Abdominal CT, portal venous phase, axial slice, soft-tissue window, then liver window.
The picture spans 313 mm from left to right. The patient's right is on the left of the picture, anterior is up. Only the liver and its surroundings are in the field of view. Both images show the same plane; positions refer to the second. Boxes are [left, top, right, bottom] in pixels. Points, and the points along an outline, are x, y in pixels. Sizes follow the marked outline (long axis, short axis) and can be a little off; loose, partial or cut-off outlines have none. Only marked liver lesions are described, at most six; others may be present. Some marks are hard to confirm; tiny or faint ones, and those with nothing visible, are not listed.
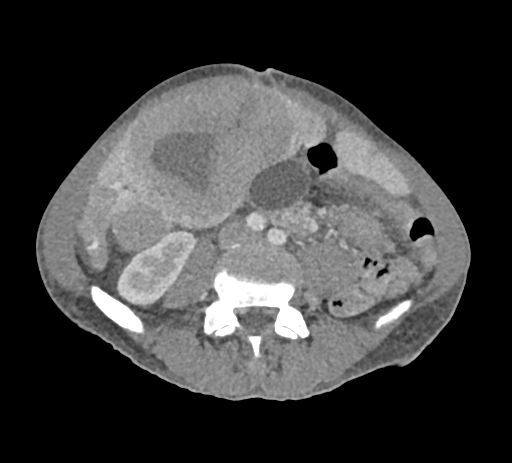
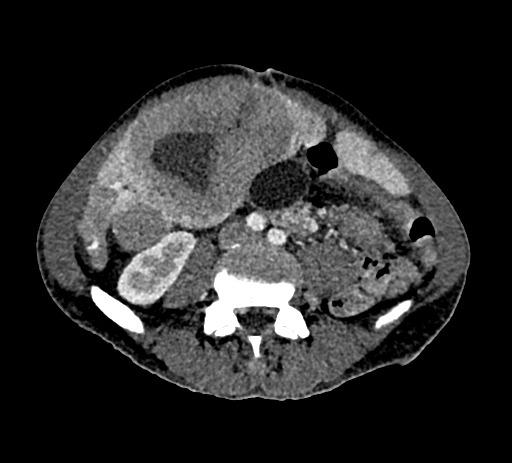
- Findings: There are three marked areas on this slice; they are parts of two liver lesions. (1) Hypoattenuating lesion, 99 by 76 mm, in the liver, within [133, 88, 293, 219]. (2a) Hypoattenuating part, in the right liver lobe, at (137, 226). This slice passes near its lower end. (2b) Slightly hypoattenuating part in the right lobe, at (103, 200). This slice passes near its lower end.
- Appearance: Lesion 1 is hypoattenuating to the liver parenchyma by about 30 HU (75 versus 105 HU). It enhances only in part, measuring from about 30 to 95 HU.
- Impression: Multiple liver lesions in both lobes, up to 9.9 cm here. All are hypoattenuating to the liver.